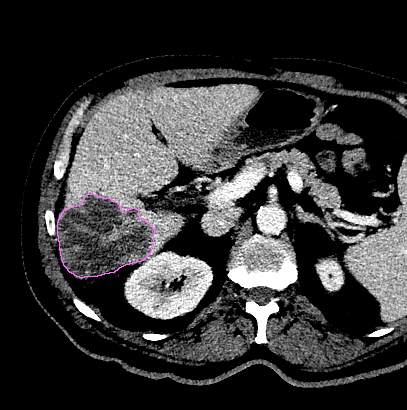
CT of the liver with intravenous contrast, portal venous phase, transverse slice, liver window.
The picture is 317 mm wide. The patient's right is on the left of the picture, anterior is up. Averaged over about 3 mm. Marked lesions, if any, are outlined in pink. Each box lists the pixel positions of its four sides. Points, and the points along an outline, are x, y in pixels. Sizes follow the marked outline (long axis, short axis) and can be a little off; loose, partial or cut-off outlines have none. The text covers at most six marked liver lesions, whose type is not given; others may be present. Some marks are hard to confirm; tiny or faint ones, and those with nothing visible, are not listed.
FINDINGS: A hypoattenuating, poorly enhancing mass is seen in the right hepatic lobe, subcapsular; it measures about 7.5 x 6.4 cm on this slice. It is hypoattenuating to the liver parenchyma by about 65 HU (35 versus 100 HU).
Impression: Hypoattenuating, poorly enhancing mass, 7.5 cm, in the right hepatic lobe.